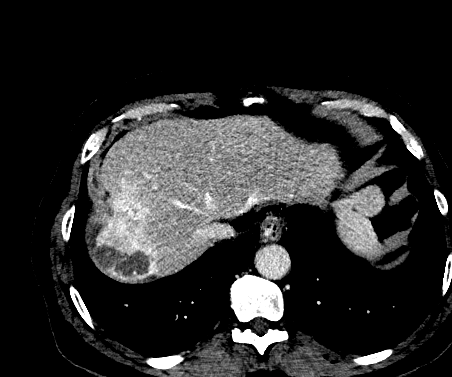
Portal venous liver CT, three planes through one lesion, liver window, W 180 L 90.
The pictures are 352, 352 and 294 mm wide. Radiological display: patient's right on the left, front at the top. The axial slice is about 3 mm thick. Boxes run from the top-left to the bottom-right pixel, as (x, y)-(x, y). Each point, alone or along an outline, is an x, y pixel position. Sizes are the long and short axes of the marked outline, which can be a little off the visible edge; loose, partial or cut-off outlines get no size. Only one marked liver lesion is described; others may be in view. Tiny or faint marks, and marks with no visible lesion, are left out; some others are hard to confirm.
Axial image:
This slice shows a poorly enhancing, hypoattenuating lesion in the right lobe, posteriorly, about 45 x 20 mm. Its attenuation is about 55 HU; the adjacent liver is about 120 HU. Location on the image: (93, 245)-(149, 276).
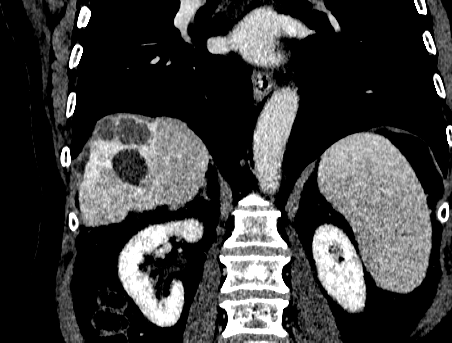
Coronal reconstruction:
59 x 36 mm overall. Position: (95, 117)-(151, 184).
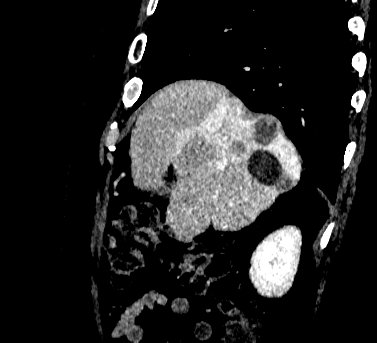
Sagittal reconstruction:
54 x 25 mm overall. Its bounding box is (248, 117)-(281, 185).
IMPRESSION: The lesion spans 46 mm transverse, 35 mm anteroposterior and 55 mm craniocaudal, volume about 24 mL.